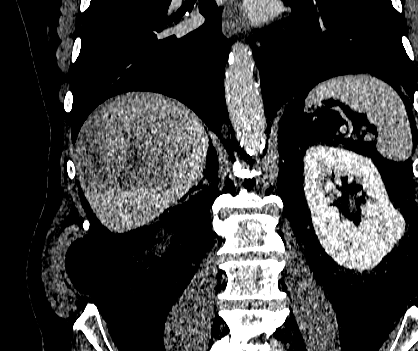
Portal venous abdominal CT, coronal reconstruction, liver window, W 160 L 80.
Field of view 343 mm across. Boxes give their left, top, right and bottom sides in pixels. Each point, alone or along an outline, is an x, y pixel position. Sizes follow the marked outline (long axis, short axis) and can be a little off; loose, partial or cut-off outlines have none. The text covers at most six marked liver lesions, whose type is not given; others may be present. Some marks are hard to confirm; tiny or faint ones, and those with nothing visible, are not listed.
This plane shows a large mass with heterogeneous enhancement in the right liver lobe. Location on the image: (137, 149).